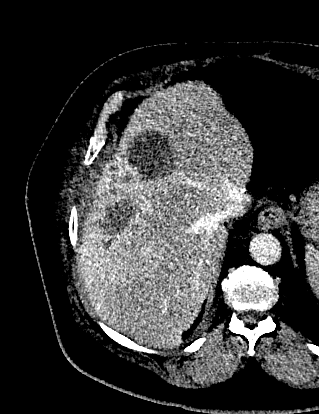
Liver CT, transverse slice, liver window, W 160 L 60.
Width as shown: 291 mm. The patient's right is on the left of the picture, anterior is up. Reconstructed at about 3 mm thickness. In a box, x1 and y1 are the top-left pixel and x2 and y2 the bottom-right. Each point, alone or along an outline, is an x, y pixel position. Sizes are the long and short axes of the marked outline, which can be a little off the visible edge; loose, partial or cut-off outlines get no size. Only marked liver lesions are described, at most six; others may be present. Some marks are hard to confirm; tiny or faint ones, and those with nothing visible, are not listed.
- Findings: This slice shows three marked areas that join into one lesion outside it. (1a) 48 by 48 mm round hypoattenuating part in the liver, within x1=127 y1=131 x2=175 y2=180. (1b) 38 by 26 mm oval hypoattenuating part in the right liver lobe, within x1=97 y1=200 x2=135 y2=234. (1c) Faintly hypoattenuating part, in the right hepatic lobe, at (118, 178).
- Appearance: Part 1a's attenuation is about 25 HU; the adjacent liver is about 75 HU.